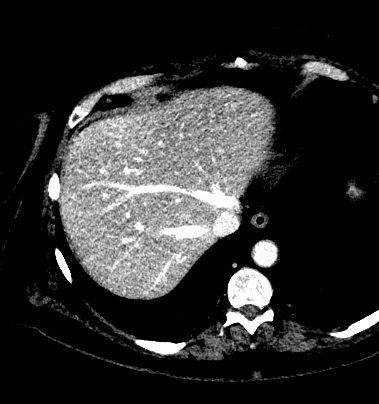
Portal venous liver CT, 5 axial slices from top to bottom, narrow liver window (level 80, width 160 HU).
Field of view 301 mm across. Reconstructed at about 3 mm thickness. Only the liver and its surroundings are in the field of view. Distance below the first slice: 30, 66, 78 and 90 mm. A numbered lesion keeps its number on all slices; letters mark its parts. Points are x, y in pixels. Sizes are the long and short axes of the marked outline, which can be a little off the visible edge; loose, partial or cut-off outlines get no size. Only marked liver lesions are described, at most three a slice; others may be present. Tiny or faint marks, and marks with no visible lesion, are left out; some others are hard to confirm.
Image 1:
No liver lesion is outlined on this slice. The liver measures about 100 HU.
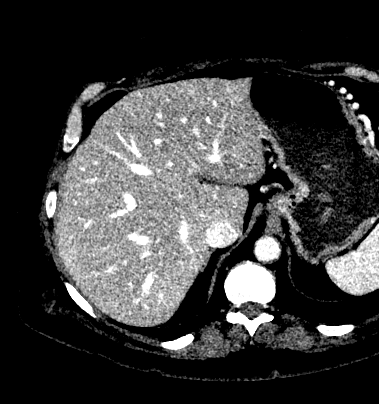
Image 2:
No marked lesion here. The liver measures about 100 HU.
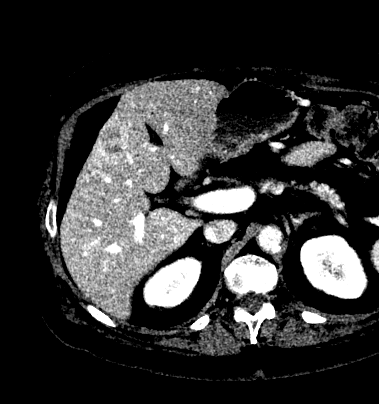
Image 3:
(1) This slice shows a hypoattenuating lesion in the right hepatic lobe, anteriorly. This slice passes near its upper end. It measures about 85 HU against about 115 HU in the liver around it. Location on the image: (111, 137).
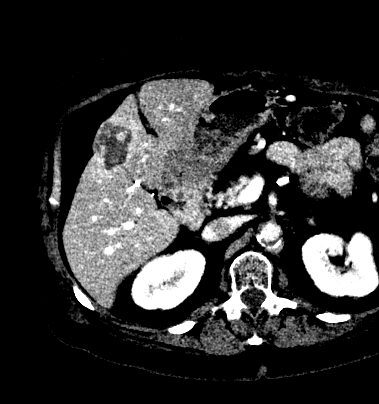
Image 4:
(1) A hypoattenuating lesion is seen in the right liver lobe, toward the front, abutting the liver capsule; it measures about 37 x 28 mm on this slice. It measures about 55 HU against about 110 HU in the liver around it. It enhances only in part, measuring from about 30 to 110 HU.
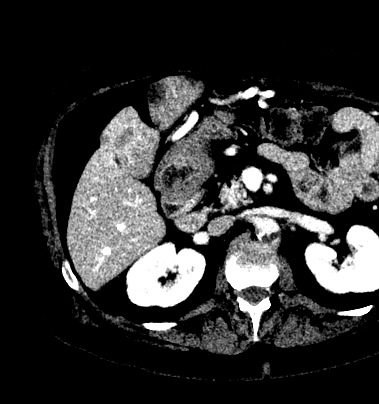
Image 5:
This slice shows at least two marked liver lesions. (2) 13 x 10 mm hypoattenuating lesion in the liver, at (156, 93). (1) Hypoattenuating lesion, in the right liver lobe, anteriorly, at (121, 140). This slice passes near its lower end. Lesion 2 is hypoattenuating to the liver parenchyma by about 75 HU (10 versus 85 HU).
Summary: The scan holds two marked liver lesions.